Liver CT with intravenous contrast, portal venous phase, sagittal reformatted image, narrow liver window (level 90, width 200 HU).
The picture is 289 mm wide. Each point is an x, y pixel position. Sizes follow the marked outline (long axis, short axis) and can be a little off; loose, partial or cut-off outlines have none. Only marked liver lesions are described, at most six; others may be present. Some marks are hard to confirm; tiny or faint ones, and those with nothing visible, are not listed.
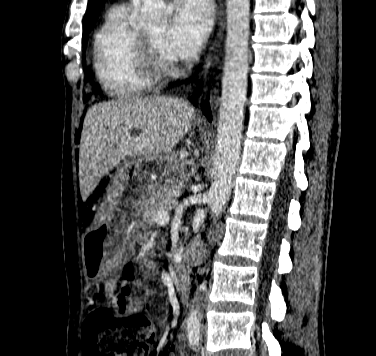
- Findings: There is a hypoattenuating lesion in the left lobe, measuring about 9 x 7 mm.
- Position: It lies at (134, 132).
- Impression: Hypoattenuating lesion in the left lobe, 9 mm on this plane.